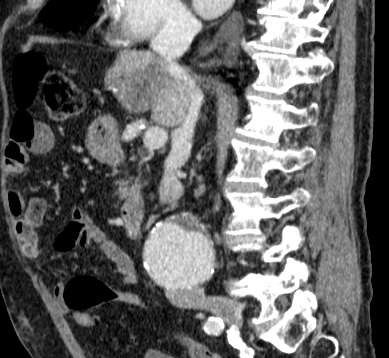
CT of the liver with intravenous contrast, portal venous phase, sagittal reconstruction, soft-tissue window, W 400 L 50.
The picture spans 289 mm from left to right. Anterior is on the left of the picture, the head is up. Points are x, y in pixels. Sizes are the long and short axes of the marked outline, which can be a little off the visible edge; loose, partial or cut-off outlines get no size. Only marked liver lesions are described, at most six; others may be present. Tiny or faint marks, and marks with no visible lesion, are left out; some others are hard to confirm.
FINDINGS: Round hypoattenuating lesion mostly in the left hepatic lobe, abutting the liver capsule, about 4.0 x 3.4 cm. Its attenuation is about 50 HU; the adjacent liver is about 100 HU. It enhances only in part, measuring from about 15 to 85 HU.
IMPRESSION: Round hypoattenuating lesion, 4.0 cm, mostly in the left hepatic lobe.